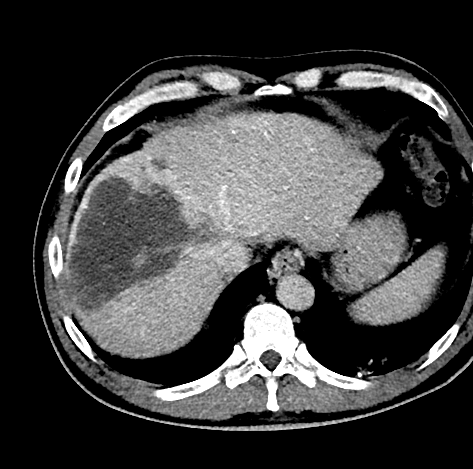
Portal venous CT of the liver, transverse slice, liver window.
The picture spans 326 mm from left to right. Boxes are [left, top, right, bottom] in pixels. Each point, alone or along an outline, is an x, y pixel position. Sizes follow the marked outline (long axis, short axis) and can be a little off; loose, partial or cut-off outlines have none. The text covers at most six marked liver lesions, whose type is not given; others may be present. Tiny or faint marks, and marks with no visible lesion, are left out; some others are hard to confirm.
FINDINGS: Two marked liver lesions are seen on this slice. (1) 111 by 76 mm hypoattenuating mass mostly in the right hepatic lobe, within [67, 177, 218, 310]. (2) 10 by 8 mm poorly enhancing, hypoattenuating focal lesion in the liver, within [152, 159, 166, 169]. Lesion 1 is hypoattenuating to the liver parenchyma by about 55 HU (30 versus 85 HU).
Conclusion: Multiple liver lesions, up to 11.1 cm here.